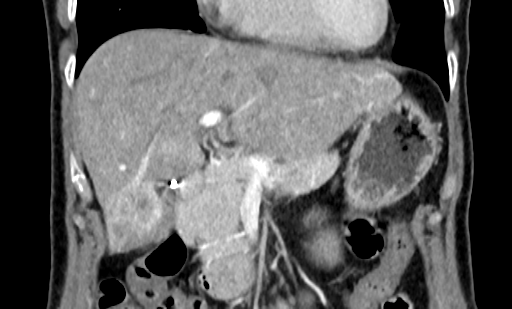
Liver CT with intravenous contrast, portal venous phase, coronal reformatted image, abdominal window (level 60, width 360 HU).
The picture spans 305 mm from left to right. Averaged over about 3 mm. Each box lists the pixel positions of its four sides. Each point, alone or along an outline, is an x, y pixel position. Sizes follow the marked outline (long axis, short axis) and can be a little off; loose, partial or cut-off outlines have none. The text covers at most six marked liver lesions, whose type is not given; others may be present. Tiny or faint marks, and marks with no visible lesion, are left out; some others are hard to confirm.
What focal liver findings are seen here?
This plane shows a lobulated hyperattenuating mass in the right liver lobe.
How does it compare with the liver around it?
Its attenuation is about 120 HU; the adjacent liver is about 95 HU. It enhances unevenly, from about 85 to 150 HU. It could be a cluster of lesions or two adjacent lesions that have merged.
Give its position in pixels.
Position: (136, 206).